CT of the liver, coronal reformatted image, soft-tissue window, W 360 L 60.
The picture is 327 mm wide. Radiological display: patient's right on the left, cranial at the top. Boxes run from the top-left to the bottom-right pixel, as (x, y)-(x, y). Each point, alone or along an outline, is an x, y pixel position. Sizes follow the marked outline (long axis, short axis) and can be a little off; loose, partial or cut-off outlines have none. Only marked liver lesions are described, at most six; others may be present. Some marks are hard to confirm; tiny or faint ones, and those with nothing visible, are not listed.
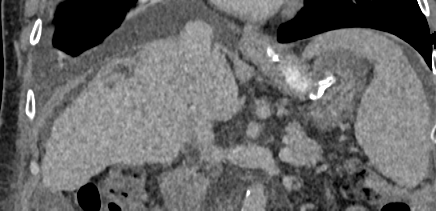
This plane shows a hypoattenuating mass in the right liver lobe. It measures about 55 HU against about 90 HU in the liver around it. It is heterogeneous, ranging from about 10 to 85 HU. Location on the image: (120, 70).